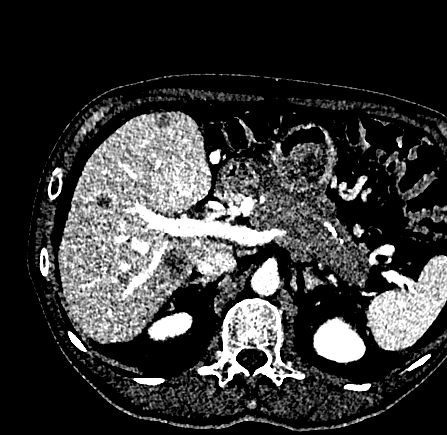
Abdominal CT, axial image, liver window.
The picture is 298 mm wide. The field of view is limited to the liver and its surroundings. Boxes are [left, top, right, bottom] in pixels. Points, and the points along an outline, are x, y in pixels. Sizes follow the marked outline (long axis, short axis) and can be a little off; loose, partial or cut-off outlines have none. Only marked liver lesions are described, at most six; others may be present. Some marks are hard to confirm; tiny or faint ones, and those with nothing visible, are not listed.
- Findings: This slice shows three marked liver lesions. (1) Round hypoattenuating focal lesion, 22 x 19 mm, in the right lobe, within [161, 250, 189, 281]. (2) Hypoattenuating lesion, in the right liver lobe, at (104, 201). This slice passes near its lower end. (3) Hypoattenuating lesion, in the liver, at (163, 121).
- Appearance: Lesion 1 measures about 70 HU against about 130 HU in the liver around it.
- Impression: Three liver lesions, the largest 2.2 cm on this slice. All are hypoattenuating to the liver.